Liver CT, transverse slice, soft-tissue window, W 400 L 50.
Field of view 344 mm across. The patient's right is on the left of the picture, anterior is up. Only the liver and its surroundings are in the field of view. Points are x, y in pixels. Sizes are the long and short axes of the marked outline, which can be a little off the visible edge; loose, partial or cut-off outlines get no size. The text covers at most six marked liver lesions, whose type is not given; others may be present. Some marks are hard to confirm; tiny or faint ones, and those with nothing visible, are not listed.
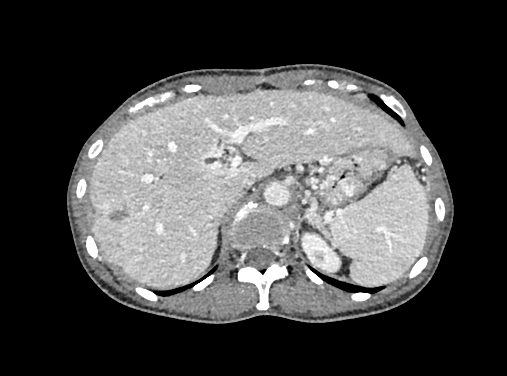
{"findings": "This slice shows a hypoattenuating lesion in the right hepatic lobe. This slice passes near its upper end.", "appearance": "It measures about 75 HU against about 155 HU in the liver around it. It is well circumscribed.", "position": "(119, 214).", "impression": "Hypoattenuating lesion in the right hepatic lobe on this slice."}